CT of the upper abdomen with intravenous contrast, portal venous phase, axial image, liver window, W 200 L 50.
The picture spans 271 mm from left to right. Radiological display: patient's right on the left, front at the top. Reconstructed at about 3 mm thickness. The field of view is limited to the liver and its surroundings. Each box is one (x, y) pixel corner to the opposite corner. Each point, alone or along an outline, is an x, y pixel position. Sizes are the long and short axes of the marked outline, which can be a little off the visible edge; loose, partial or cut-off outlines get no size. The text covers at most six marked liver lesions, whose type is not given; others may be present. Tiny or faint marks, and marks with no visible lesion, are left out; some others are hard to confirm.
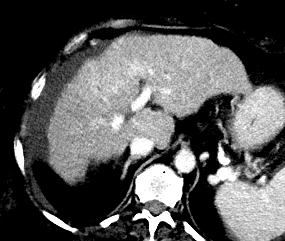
Findings: Faintly hyperattenuating lesion in the liver. It measures about 100 HU against about 85 HU in the liver around it. It lies at (107, 78).
IMPRESSION: Faintly hyperattenuating lesion in the liver on this slice.